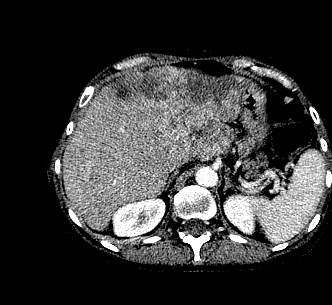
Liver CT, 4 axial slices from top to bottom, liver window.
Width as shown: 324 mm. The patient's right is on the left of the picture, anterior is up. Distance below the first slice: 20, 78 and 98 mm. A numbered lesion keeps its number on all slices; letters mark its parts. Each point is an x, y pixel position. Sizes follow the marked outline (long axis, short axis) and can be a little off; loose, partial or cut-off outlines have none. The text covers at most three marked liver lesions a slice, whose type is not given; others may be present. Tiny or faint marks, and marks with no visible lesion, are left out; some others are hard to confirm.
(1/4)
There are three marked areas on this slice; they are parts of two liver lesions. (1a) 56 by 24 mm hypoattenuating part in the liver, at (150, 87). (1b) Hypoattenuating part, in the left lobe, at (198, 89). (2) Hypoattenuating focal lesion in the liver, at (202, 133). Part 1a measures about 55 HU against about 85 HU in the liver around it.
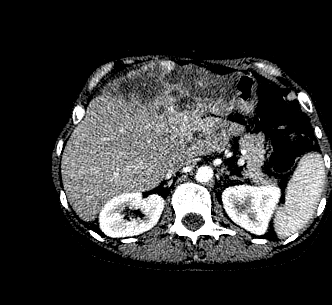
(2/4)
This slice shows two marked liver lesions. (1) Lobulated hypoattenuating mass lesion, 119 by 41 mm overall, mainly in the left lobe, at (143, 89). (2) Hypoattenuating focal lesion in the liver, at (201, 137). Lesion 1 measures about 50 HU against about 85 HU in the liver around it. Its outline is notched, as when neighboring lesions touch.
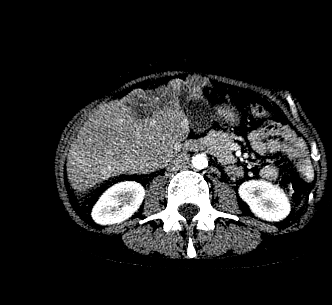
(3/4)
(3) There is an ovoid hypoattenuating lesion in the liver, measuring about 48 by 29 mm. It is hypoattenuating to the liver parenchyma by about 25 HU (55 versus 80 HU).
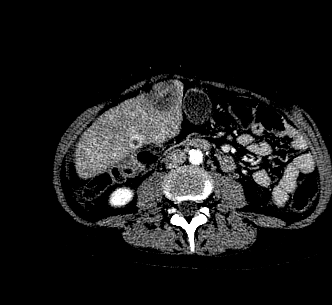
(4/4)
Two focal liver lesions are marked on this slice. (3) 34 by 27 mm hypoattenuating lesion in the liver, at (164, 97). (4) Rounded mildly hypoattenuating lesion, 12 by 11 mm, in the right hepatic lobe, at (133, 142). Lesion 3's attenuation is about 55 HU; the adjacent liver is about 80 HU.
IMPRESSION: Four marked liver lesions are seen on these slices in both lobes.